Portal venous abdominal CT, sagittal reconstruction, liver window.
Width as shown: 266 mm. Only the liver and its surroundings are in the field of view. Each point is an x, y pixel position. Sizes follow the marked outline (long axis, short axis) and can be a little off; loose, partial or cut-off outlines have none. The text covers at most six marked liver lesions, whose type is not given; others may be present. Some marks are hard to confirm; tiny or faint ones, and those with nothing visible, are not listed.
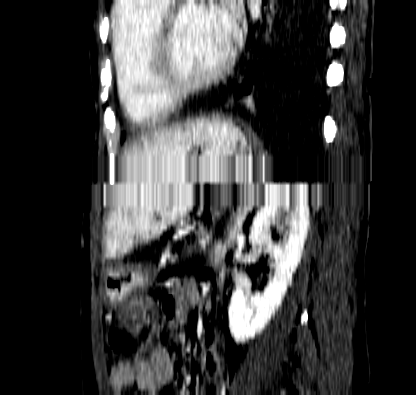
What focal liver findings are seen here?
There is a hypoattenuating lesion in the left hepatic lobe, measuring about 9 by 7 mm. At this size it is too small to characterize.
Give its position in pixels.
Location on the image: (155, 218).